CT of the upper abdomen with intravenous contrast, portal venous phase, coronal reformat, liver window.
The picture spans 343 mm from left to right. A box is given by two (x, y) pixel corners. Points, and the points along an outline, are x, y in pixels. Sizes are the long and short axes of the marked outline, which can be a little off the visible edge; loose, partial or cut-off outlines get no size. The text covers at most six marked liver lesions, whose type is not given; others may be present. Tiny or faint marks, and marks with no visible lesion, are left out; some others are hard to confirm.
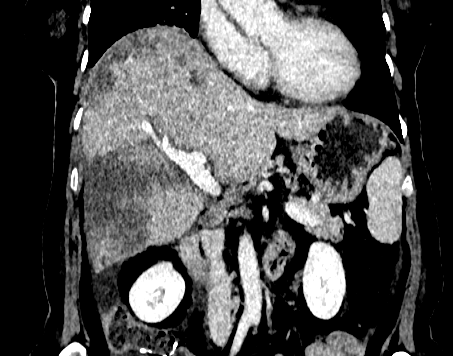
FINDINGS: One marked liver lesion appears as at least four separate parts on this plane. (1a) Large poorly enhancing, hypoattenuating part in the right lobe, at (116, 183). (1b) Large poorly enhancing, hypoattenuating part, in the right lobe, subcapsular, at (101, 80). (1c) 1.4 x 1.0 cm ovoid hypoattenuating part in the liver, within (189, 70)-(203, 86). (1d) 1.0 x 0.9 cm round hypoattenuating part in the liver, within (176, 54)-(188, 65). Part 1a measures about 40 HU against about 75 HU in the liver around it. Its outline is notched, as when neighboring lesions touch.